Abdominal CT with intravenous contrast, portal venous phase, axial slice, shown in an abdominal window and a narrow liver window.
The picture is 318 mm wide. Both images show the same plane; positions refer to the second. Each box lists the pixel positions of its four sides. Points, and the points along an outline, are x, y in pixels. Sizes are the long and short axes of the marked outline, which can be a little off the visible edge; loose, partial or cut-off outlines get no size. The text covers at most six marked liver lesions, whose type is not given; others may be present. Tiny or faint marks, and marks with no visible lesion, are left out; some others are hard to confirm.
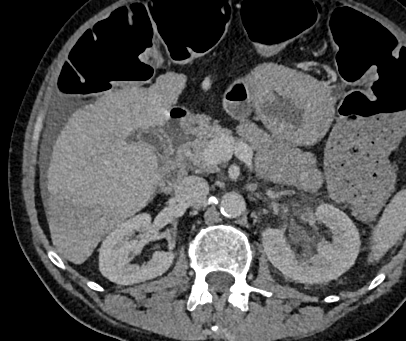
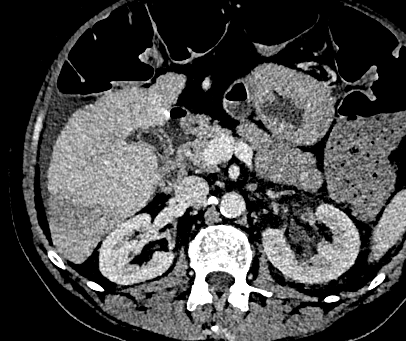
{"findings": "A slightly hypoattenuating lesion is seen in the right liver lobe.", "appearance": "It measures about 55 HU against about 65 HU in the liver around it.", "position": "(69, 213).", "impression": "Slightly hypoattenuating lesion in the right liver lobe on this slice."}